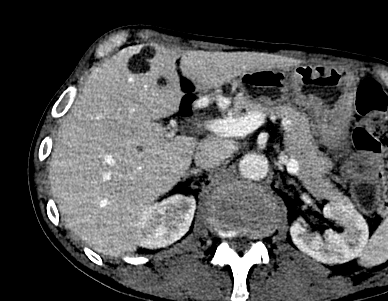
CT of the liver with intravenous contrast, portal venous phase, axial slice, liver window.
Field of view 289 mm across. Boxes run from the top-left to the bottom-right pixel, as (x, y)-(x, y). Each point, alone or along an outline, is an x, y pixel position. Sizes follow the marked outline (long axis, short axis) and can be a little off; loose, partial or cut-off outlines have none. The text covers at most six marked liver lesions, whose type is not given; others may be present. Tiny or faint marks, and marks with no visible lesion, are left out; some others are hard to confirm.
This slice shows three marked liver lesions. (1) Oval hypoattenuating focal lesion, 2.4 x 1.6 cm, in the liver, outline (146, 46) (152, 47) (154, 49) (153, 56) (148, 60) (149, 68) (143, 72) (131, 71) (128, 67) (129, 60) (132, 56) (139, 53) (141, 49). (2) Hypoattenuating lesion, 0.7 cm, in the liver, outline (161, 77) (164, 78) (166, 81) (164, 85) (160, 85) (158, 83) (158, 80). (3) 0.5 cm hypoattenuating focal lesion in the right liver lobe, outline (137, 146) (142, 146) (143, 148) (141, 150) (138, 150). Lesion 3 is too small to characterize. Lesion 1's attenuation is about 10 HU; the adjacent liver is about 110 HU. It is well circumscribed.